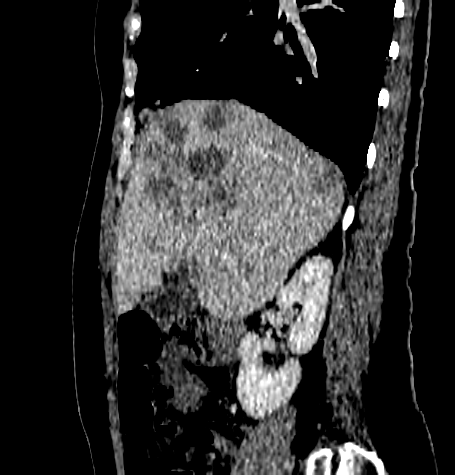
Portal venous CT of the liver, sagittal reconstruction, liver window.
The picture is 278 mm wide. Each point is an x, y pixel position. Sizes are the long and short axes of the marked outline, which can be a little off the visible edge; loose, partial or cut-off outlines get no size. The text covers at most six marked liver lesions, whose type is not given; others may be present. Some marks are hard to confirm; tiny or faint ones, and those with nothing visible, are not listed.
Description: This plane shows three marked areas, which belong to two liver lesions. (1a) Large hypoattenuating part, in the liver, at (206, 167). (1b) Hypoattenuating part, mainly in the right lobe, at (222, 120). (2) Hypoattenuating, poorly enhancing lesion, 1.8 x 1.3 cm, in the right hepatic lobe, abutting the liver capsule, at (328, 181). Part 1a measures about 55 HU against about 90 HU in the liver around it. It enhances only in part, measuring from about 25 to 85 HU. It may consist of adjoining lesions.
Conclusion: Multiple liver lesions. All are hypoattenuating to the liver.